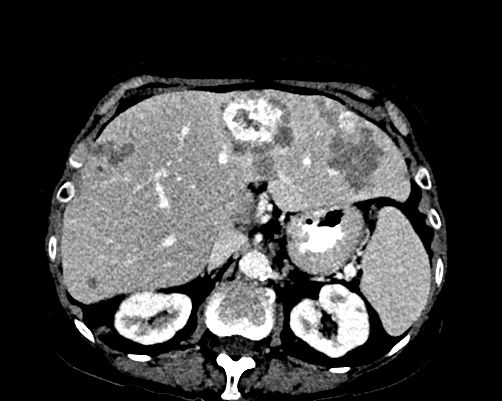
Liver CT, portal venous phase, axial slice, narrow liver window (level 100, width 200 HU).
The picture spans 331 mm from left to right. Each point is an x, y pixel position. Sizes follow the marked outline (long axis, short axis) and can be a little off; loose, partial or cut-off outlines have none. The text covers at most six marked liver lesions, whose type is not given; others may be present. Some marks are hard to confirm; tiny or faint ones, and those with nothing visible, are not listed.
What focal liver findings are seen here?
This slice shows at least four marked liver lesions. (1) Lesion with heterogeneous contrast enhancement, 6.0 x 4.5 cm, in the left liver lobe, subcapsular, at (255, 123). (2) Hypoattenuating mass lesion in the left hepatic lobe, 6.6 x 3.7 cm overall, at (356, 154). (3) Oval hypoattenuating lesion mostly in the right hepatic lobe, at (115, 154). It is larger on the slices above. (4) 0.7 cm hypoattenuating lesion in the right hepatic lobe, at (92, 282). Lesion 4 is too small to characterize.